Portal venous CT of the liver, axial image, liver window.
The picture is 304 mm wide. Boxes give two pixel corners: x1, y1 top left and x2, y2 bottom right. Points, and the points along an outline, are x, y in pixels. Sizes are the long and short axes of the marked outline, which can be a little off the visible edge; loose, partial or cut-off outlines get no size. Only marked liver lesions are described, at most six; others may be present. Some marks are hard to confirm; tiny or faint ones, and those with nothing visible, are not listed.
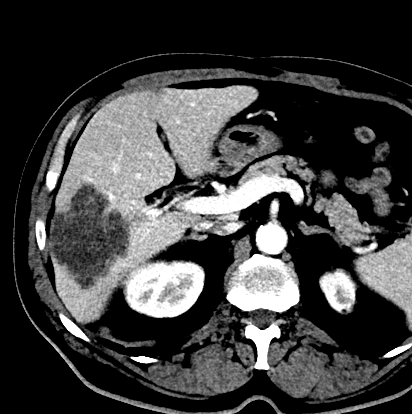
Findings: A hypoattenuating, poorly enhancing mass lesion is seen in the right lobe; it measures about 78 x 59 mm on this slice. Its attenuation is about 35 HU; the adjacent liver is about 100 HU. It lies within x1=49 y1=184 x2=129 y2=288.
Conclusion: Hypoattenuating, poorly enhancing mass lesion in the right lobe, 7.8 cm on this slice.